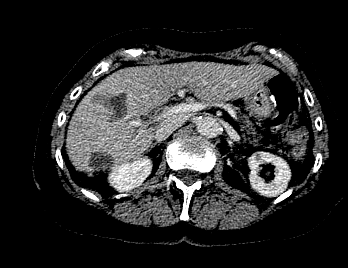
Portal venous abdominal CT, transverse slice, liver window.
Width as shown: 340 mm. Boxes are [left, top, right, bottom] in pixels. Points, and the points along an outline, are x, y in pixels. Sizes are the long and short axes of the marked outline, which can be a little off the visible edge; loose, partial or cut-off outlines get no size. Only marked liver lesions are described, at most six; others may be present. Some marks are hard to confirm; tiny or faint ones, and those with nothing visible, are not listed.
Description: This slice shows two marked liver lesions. (1) Poorly enhancing, hypoattenuating mass lesion, 36 x 29 mm overall, in the right liver lobe, anteriorly, within [93, 93, 126, 120]. (2) Oval hypoattenuating, poorly enhancing lesion, 25 x 19 mm, in the right liver lobe, within [89, 152, 113, 170]. Lesion 1 measures about 50 HU against about 95 HU in the liver around it. It could be a cluster of lesions or two adjacent lesions that have merged.
Summary: Multiple liver lesions in the right lobe, up to 3.6 cm here.